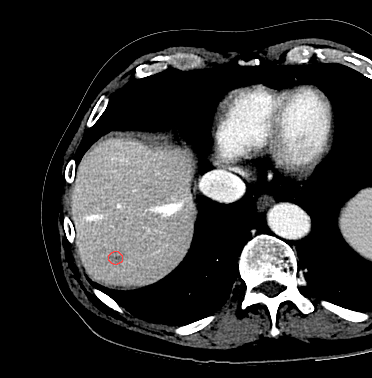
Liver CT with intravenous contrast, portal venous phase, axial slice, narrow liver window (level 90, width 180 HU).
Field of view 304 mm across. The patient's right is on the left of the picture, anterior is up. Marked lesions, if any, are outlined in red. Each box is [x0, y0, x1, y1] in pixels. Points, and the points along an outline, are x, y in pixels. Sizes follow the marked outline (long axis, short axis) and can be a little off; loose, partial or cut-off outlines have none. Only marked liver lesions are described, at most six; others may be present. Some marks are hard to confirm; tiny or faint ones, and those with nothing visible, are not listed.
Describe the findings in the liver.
This slice shows a rounded hypoattenuating lesion in the right lobe, toward the back, about 11 by 10 mm.
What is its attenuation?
It measures about 90 HU against about 110 HU in the liver around it.